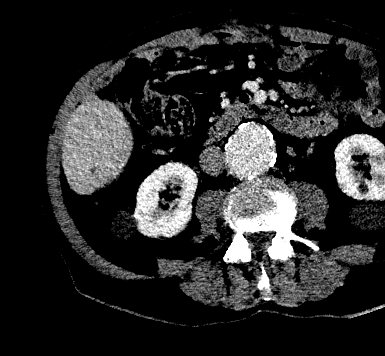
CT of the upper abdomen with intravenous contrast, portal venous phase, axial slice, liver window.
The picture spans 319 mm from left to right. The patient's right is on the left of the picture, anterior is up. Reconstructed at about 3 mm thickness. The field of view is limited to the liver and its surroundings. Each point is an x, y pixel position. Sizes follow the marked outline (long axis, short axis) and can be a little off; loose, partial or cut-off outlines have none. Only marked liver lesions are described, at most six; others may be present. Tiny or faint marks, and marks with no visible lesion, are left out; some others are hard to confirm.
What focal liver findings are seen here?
Hypoattenuating lesion in the right liver lobe, about 3 mm. At this size it is too small to characterize.
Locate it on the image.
Position: (93, 170).